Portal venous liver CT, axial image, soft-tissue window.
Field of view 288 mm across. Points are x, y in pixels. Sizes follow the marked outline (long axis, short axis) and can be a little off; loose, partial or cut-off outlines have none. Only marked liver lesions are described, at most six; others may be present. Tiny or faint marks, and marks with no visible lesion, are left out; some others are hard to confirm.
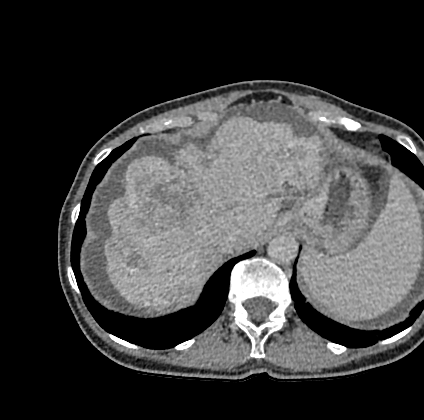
Description: This slice shows a large hypoattenuating mass mainly in the right lobe. Its attenuation is about 75 HU; the adjacent liver is about 95 HU. It shows heterogeneous contrast enhancement, from about 40 to 110 HU. It could be a cluster of lesions or two adjacent lesions that have merged. Location on the image: (162, 198).
IMPRESSION: Large hypoattenuating mass mainly in the right lobe.